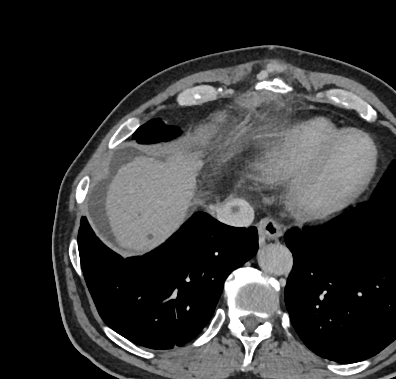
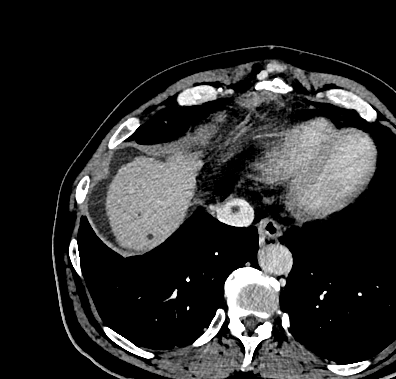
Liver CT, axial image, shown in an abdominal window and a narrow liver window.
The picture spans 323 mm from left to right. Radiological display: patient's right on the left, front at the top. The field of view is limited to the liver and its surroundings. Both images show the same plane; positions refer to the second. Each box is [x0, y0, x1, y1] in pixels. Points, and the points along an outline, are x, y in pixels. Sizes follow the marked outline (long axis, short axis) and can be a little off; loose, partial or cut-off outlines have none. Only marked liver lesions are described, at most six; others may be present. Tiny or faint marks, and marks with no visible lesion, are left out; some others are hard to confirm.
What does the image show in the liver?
There is a hypoattenuating lesion in the liver, measuring about 4 mm. At this size it is too small to characterize.
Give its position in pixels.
It lies within [148, 235, 152, 238].